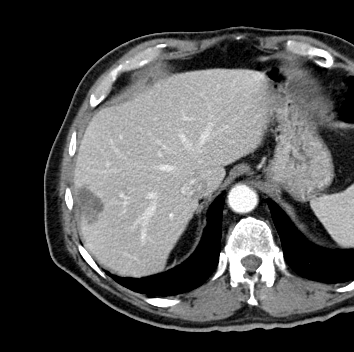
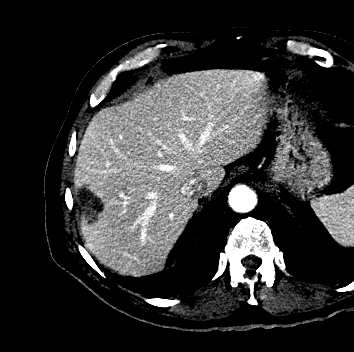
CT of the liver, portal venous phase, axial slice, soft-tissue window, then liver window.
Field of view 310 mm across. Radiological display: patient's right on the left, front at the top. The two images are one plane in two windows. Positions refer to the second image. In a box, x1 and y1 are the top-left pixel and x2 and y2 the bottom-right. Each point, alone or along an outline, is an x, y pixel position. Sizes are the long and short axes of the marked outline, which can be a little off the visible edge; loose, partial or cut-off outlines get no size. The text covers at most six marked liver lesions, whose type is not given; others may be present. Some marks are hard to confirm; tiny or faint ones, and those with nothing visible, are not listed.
A poorly enhancing, hypoattenuating mass is seen in the right liver lobe. This slice passes near its upper end. It measures about 45 HU against about 120 HU in the liver around it. Its margin is well defined. Position: (88, 206).